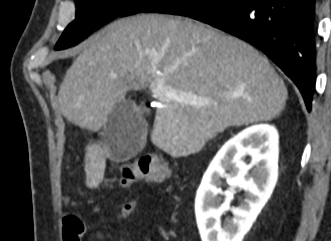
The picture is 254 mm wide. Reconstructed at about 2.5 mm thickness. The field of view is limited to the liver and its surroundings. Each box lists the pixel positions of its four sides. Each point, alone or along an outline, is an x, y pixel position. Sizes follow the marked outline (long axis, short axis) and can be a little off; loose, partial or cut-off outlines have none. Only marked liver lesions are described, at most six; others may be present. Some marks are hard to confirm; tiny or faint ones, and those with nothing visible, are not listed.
Liver CT, sagittal reconstruction, soft-tissue window.
Description: A hypoattenuating focal lesion is seen in the right hepatic lobe. Only its margin lies in this plane. Its attenuation is about 30 HU; the adjacent liver is about 60 HU. Position: (133, 82).
Impression: Hypoattenuating focal lesion in the right hepatic lobe.